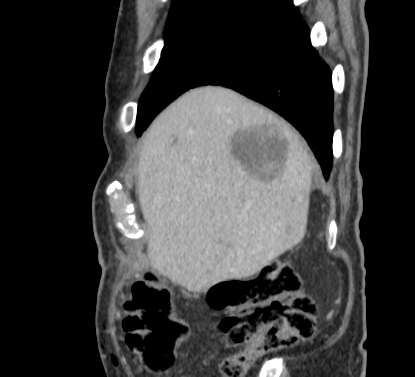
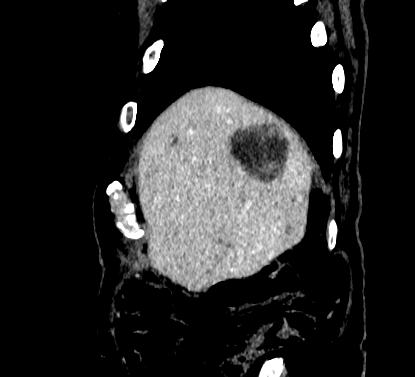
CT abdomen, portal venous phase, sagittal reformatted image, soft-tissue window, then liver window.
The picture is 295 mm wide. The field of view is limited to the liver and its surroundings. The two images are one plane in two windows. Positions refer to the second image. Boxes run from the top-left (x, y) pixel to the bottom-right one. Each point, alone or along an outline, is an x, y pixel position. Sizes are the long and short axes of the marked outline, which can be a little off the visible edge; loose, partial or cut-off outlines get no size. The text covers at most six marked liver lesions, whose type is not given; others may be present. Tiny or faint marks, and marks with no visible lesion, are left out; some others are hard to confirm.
Description: A rounded poorly enhancing, hypoattenuating mass lesion is seen in the right lobe, posteriorly; it measures about 4.6 x 3.9 cm on this plane. It is hypoattenuating to the liver parenchyma by about 65 HU (40 versus 105 HU). Position: (231, 124) to (288, 182).
Summary: Rounded poorly enhancing, hypoattenuating mass lesion, 4.6 cm, in the right lobe.